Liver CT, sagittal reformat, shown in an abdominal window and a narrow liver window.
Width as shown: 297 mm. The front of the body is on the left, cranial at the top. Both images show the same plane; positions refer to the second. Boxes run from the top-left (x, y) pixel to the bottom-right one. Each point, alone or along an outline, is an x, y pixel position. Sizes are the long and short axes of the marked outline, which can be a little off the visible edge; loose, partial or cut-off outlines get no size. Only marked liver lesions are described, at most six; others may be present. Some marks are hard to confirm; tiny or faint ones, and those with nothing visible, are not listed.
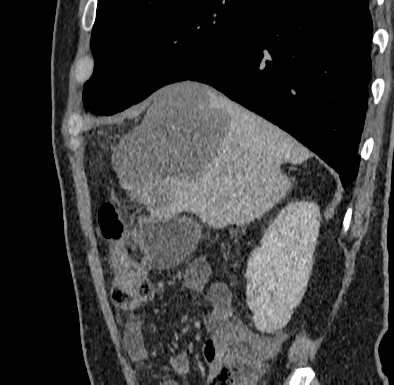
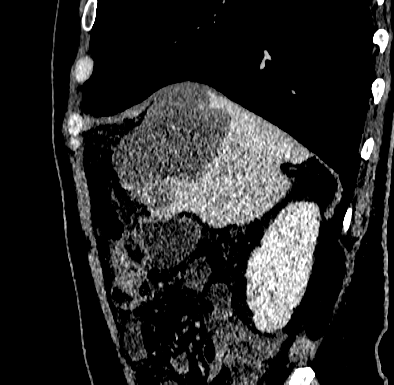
Large hypoattenuating lesion in the right hepatic lobe, subcapsular. It is hypoattenuating to the liver parenchyma by about 45 HU (35 versus 80 HU). Position: (176, 143).